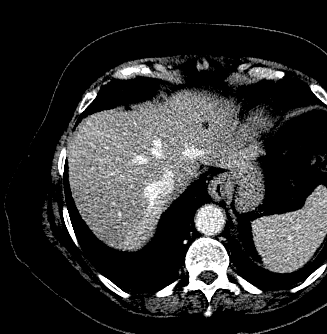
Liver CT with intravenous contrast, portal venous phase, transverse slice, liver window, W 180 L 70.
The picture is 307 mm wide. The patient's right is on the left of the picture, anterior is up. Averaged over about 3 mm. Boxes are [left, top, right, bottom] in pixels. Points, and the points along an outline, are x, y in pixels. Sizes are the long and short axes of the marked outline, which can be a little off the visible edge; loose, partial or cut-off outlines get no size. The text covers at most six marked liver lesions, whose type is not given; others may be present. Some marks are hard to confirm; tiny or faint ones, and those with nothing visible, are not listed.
A hypoattenuating lesion is seen in the left hepatic lobe; it measures about 0.7 cm on this slice. At this size it is too small to characterize. Position: [202, 122, 208, 128].